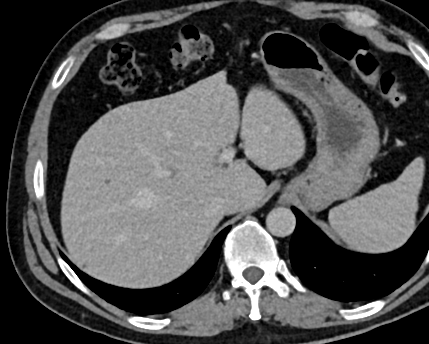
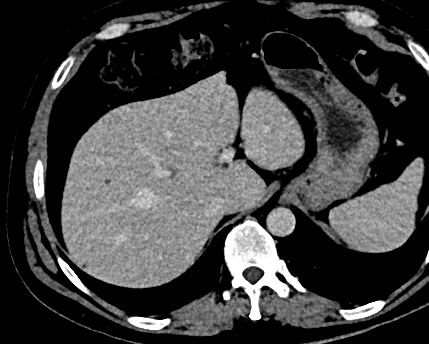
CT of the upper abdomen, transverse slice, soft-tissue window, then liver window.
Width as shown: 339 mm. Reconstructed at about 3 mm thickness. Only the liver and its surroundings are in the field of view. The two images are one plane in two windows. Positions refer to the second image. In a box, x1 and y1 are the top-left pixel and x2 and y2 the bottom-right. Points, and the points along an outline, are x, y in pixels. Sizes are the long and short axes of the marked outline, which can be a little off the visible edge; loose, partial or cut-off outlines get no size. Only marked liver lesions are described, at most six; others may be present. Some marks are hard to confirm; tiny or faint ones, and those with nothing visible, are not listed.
- Findings: Two marked liver lesions are seen on this slice. (1) Hypoattenuating lesion, 5 mm, in the right liver lobe, within x1=105 y1=179 x2=110 y2=184. (2) Hypoattenuating lesion, 5 mm, in the right lobe, toward the back, abutting the liver capsule, within x1=82 y1=263 x2=87 y2=268. At this size, both are too small to characterize.
- Impression: Two liver lesions in the right lobe, the largest 5 mm on this slice.